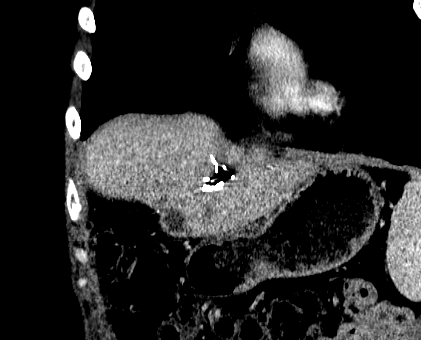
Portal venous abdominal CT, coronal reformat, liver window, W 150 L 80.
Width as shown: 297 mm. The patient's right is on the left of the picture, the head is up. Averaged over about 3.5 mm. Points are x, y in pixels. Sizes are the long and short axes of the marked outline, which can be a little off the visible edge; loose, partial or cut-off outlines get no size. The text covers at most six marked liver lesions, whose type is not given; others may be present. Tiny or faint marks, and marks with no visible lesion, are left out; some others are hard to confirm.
FINDINGS: Two focal liver lesions are marked on this plane. (1) 17 by 14 mm poorly enhancing, hypoattenuating focal lesion in the liver, at (174, 219). (2) Hypoattenuating lesion, in the liver, at (208, 212). This plane passes near its edge. Lesion 1 is hypoattenuating to the liver parenchyma by about 50 HU (35 versus 85 HU).
IMPRESSION: Multiple liver lesions, up to 1.7 cm here.